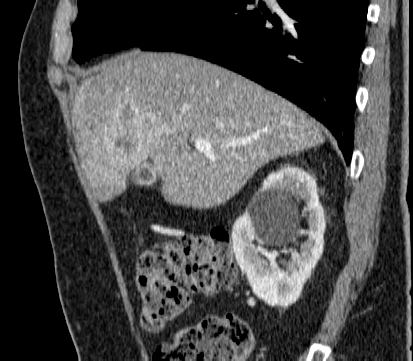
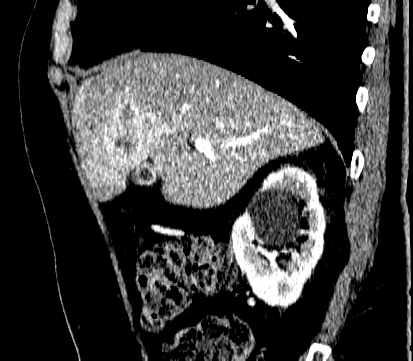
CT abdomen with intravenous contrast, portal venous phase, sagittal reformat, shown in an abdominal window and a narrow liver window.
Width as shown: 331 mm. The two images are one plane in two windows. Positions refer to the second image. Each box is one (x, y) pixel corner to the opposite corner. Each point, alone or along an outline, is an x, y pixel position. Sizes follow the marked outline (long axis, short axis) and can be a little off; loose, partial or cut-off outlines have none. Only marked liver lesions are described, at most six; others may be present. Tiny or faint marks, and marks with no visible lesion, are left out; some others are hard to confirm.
FINDINGS: This plane shows a lobulated lesion with heterogeneous enhancement in the liver. It ranges from about 50 to 140 HU. It could be a cluster of lesions or two adjacent lesions that have merged. It lies at (128, 143).
Conclusion: Lobulated lesion with heterogeneous enhancement in the liver.